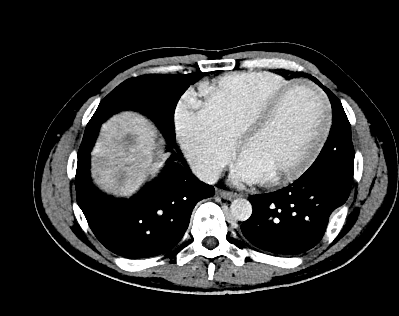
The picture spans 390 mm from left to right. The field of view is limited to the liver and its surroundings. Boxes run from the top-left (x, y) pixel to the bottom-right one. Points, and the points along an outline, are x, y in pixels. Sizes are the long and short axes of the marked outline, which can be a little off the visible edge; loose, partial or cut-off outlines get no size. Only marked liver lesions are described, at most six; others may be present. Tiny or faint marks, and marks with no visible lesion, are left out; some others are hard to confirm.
Portal venous liver CT, transverse slice, narrow liver window (level 60, width 160 HU).
A large mass is seen mostly in the right hepatic lobe. It lies at (124, 145).